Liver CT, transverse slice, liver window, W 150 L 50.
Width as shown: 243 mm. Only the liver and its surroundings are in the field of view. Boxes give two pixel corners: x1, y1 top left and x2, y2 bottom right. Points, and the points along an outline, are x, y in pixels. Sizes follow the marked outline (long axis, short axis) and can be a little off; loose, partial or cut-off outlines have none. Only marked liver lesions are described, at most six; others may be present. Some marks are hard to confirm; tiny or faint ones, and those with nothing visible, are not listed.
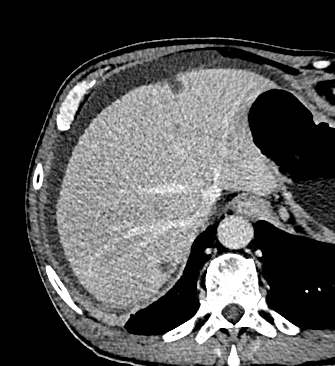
Findings: Two focal liver lesions are marked on this slice. (1) 11 by 10 mm hypoattenuating lesion in the left hepatic lobe, within x1=169 y1=79 x2=182 y2=93. (2) 10 by 9 mm rounded hypoattenuating lesion in the right liver lobe, toward the back, within x1=158 y1=261 x2=171 y2=272. Lesion 1 is hypoattenuating to the liver parenchyma by about 45 HU (30 versus 75 HU).
Summary: Multiple liver lesions in both lobes, up to 1.1 cm here.